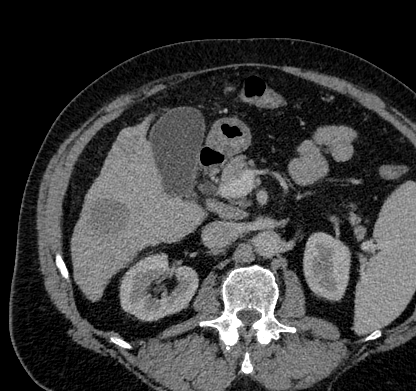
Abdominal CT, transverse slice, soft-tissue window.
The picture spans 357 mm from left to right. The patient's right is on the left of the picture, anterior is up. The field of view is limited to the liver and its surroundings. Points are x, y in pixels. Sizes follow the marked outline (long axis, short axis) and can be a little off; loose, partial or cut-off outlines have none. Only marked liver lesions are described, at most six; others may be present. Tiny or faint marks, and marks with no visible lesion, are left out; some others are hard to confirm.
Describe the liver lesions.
A round hypoattenuating lesion is seen in the right lobe; it measures about 3.7 x 3.1 cm on this slice.
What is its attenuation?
Its attenuation is about 45 HU; the adjacent liver is about 75 HU.